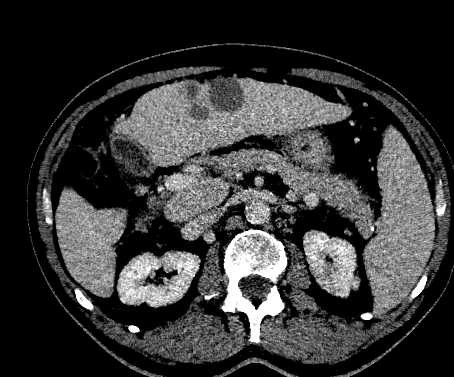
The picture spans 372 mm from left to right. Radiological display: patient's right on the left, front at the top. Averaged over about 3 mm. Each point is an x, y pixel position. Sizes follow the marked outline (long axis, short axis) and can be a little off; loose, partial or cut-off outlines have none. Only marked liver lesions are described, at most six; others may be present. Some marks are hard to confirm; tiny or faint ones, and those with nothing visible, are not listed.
CT of the liver, portal venous phase, axial slice, liver window.
Description: Poorly enhancing, hypoattenuating lesion mainly in the left lobe, subcapsular. It is larger on the slices above. It is hypoattenuating to the liver parenchyma by about 55 HU (50 versus 105 HU). Its outline is notched, as when neighboring lesions touch. It lies at (225, 93).
Impression: Poorly enhancing, hypoattenuating lesion mainly in the left lobe on this slice.